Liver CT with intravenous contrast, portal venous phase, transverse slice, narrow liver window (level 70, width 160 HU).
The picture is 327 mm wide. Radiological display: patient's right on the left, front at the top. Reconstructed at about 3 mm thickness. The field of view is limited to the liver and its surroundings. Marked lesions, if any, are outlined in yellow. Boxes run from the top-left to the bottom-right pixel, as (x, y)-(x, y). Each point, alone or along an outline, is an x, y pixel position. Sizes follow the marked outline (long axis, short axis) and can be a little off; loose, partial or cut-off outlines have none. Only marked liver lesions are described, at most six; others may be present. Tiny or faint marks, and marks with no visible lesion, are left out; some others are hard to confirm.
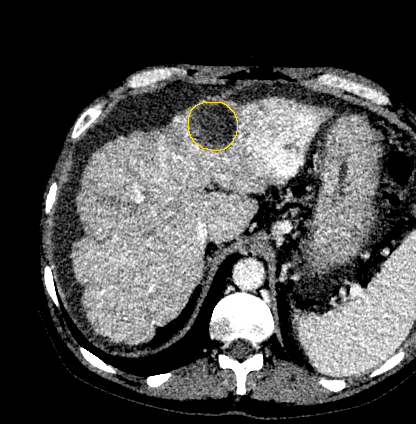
On this image: There is a hypoattenuating mass in the left lobe, measuring about 40 x 38 mm. It is hypoattenuating to the liver parenchyma by about 65 HU (30 versus 95 HU).
IMPRESSION: Hypoattenuating mass, 4.0 cm, in the left lobe.